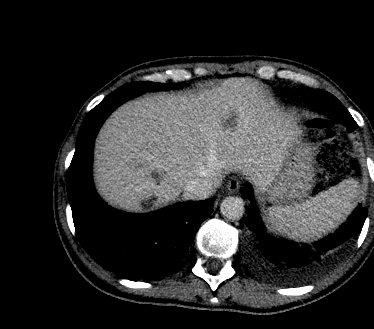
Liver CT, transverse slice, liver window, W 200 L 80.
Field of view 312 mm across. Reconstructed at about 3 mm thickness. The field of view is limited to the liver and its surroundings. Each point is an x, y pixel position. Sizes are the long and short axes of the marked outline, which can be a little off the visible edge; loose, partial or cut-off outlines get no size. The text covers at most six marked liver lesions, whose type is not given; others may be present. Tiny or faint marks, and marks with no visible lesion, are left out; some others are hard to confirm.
- Findings: Three marked liver lesions are seen on this slice. (1) 17 x 13 mm hypoattenuating lesion in the left liver lobe, at (230, 121). (2) Ovoid hypoattenuating lesion, 15 x 10 mm, in the right liver lobe, subcapsular, at (147, 204). (3) 12 x 11 mm hypoattenuating lesion in the liver, at (157, 175).
- Appearance: Lesion 1 measures about 60 HU against about 95 HU in the liver around it.
- Impression: Multiple liver lesions in both lobes, up to 1.7 cm here. All are hypoattenuating to the liver.